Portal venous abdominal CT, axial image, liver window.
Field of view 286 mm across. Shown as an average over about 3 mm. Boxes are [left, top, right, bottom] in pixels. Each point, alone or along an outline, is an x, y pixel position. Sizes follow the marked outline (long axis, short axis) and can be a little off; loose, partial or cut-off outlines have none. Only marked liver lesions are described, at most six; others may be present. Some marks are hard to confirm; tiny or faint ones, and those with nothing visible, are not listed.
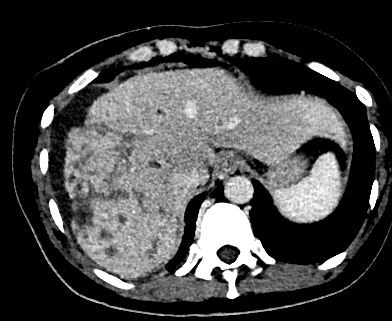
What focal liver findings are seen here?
This slice shows seven marked areas, which belong to six liver lesions. (1a) Large hypoattenuating part in the right hepatic lobe, at (83, 167). (1b) Part, in the right lobe, at (122, 144). (2) 9 mm hypoattenuating lesion in the right hepatic lobe, posteriorly, outline 110,246 116,249 116,253 112,256 109,256 105,252 105,250. (3) 7 x 5 mm hypoattenuating lesion in the right lobe, posteriorly, outline 102,232 108,233 109,236 106,238 101,237 100,235. (4) 7 x 4 mm hypoattenuating lesion in the right lobe, outline 154,161 159,164 158,167 153,166 150,163. (5) 5 mm hypoattenuating lesion in the right hepatic lobe, toward the back, outline 119,216 122,216 124,220 121,221 119,219. Lesions 2, 3, 4 and 5 are too small to characterize.